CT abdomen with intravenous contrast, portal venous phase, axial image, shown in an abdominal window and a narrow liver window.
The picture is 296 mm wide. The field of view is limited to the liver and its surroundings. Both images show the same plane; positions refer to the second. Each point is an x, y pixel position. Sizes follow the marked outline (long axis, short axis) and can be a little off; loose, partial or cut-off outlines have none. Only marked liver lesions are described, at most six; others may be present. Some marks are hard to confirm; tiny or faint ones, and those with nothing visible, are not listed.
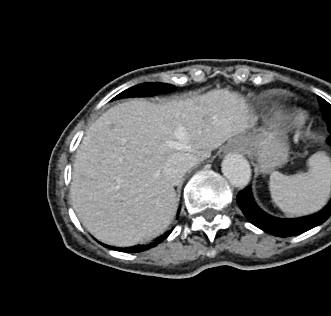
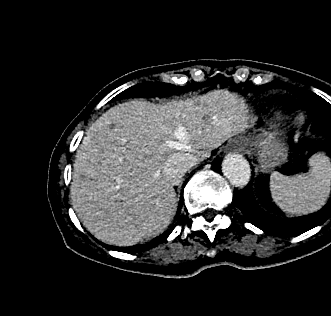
This slice shows at least two marked liver lesions. (1) Hypoattenuating focal lesion, 0.5 cm, in the right lobe, at (112, 126). (2) 0.4 cm hypoattenuating lesion in the right liver lobe, at (82, 177). At this size, both are too small to characterize.